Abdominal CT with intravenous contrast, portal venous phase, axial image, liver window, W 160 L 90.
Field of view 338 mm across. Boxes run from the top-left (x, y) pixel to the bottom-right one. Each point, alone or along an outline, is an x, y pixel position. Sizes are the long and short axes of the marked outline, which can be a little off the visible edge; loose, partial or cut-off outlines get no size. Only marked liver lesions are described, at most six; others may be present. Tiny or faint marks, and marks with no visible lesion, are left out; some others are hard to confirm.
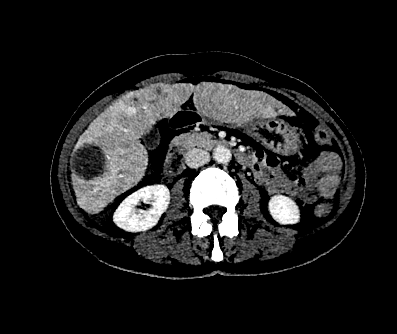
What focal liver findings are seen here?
Round hypoattenuating lesion in the right liver lobe, about 3.1 x 3.0 cm.
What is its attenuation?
Its attenuation is about 30 HU; the adjacent liver is about 105 HU. Its margin is well defined.
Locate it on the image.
Position: (72, 144) to (105, 179).